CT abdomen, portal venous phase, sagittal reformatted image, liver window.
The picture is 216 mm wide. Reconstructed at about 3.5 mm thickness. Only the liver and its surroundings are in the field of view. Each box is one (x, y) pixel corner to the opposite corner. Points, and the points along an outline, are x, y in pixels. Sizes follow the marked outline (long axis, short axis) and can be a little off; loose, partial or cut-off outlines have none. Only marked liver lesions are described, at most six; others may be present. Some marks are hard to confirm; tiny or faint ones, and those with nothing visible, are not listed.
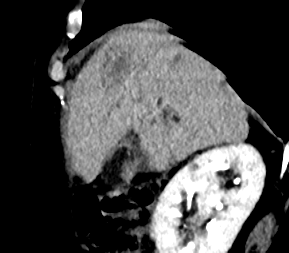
A mildly hypoattenuating lesion is seen in the right liver lobe. Its attenuation is about 75 HU; the adjacent liver is about 90 HU. It lies at (117, 64).